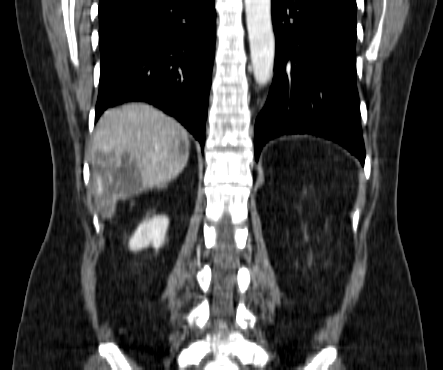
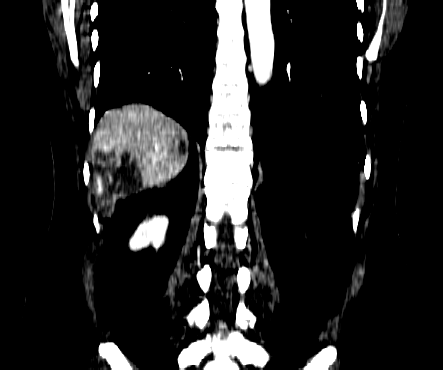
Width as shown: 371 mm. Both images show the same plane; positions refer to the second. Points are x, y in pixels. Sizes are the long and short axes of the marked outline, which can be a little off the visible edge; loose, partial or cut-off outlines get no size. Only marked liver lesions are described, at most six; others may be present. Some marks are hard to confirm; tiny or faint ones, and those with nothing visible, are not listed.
CT of the upper abdomen, coronal reformat, soft-tissue window, then liver window.
FINDINGS: Two marked liver lesions are seen on this plane. (1) Hypoattenuating mass lesion, 57 x 46 mm, in the right lobe, subcapsular, at (114, 176). (2) Oval hypoattenuating lesion in the liver, abutting the liver capsule, at (180, 145). Only its margin lies in this plane. Lesion 1 measures about 35 HU against about 95 HU in the liver around it. Its attenuation is heterogeneous, from about 5 to 85 HU.
Summary: Two liver lesions, the largest 5.7 cm on this plane.